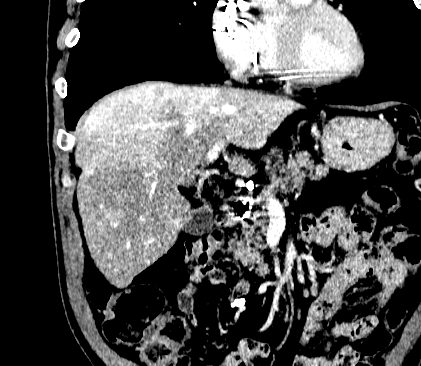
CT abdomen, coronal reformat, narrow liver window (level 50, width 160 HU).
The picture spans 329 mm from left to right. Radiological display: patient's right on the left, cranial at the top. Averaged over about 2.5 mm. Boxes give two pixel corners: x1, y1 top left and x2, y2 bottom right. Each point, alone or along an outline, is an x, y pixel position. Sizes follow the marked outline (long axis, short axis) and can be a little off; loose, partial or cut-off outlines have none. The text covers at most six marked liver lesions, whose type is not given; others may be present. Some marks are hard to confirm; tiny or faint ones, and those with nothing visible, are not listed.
There is a slightly hypoattenuating mass in the right liver lobe. It measures about 65 HU against about 75 HU in the liver around it. Position: (131, 181).